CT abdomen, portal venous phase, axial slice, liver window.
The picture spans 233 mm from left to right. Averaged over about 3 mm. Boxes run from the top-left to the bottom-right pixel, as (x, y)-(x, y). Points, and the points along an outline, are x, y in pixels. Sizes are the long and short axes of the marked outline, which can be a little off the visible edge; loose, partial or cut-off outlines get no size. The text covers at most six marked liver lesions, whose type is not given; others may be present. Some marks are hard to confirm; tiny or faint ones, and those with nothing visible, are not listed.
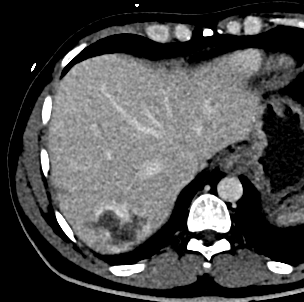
FINDINGS: A lobulated hypoattenuating mass lesion is seen in the right hepatic lobe, posteriorly. It measures about 55 HU against about 115 HU in the liver around it. It is partially enhancing, ranging from about 35 to 85 HU. Its outline is notched, as when neighboring lesions touch. Position: (121, 232).
Conclusion: Lobulated hypoattenuating mass lesion in the right hepatic lobe on this slice.